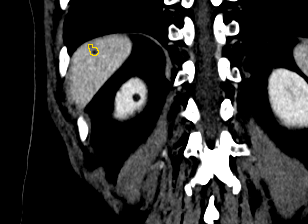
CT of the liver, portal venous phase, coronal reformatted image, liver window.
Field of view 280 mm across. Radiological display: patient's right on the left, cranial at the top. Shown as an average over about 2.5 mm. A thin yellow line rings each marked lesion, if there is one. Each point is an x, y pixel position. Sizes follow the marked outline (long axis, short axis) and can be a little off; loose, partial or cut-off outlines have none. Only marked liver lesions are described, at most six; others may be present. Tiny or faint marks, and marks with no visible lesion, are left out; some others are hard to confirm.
There is a hypoattenuating lesion in the right hepatic lobe, measuring about 10 by 6 mm.